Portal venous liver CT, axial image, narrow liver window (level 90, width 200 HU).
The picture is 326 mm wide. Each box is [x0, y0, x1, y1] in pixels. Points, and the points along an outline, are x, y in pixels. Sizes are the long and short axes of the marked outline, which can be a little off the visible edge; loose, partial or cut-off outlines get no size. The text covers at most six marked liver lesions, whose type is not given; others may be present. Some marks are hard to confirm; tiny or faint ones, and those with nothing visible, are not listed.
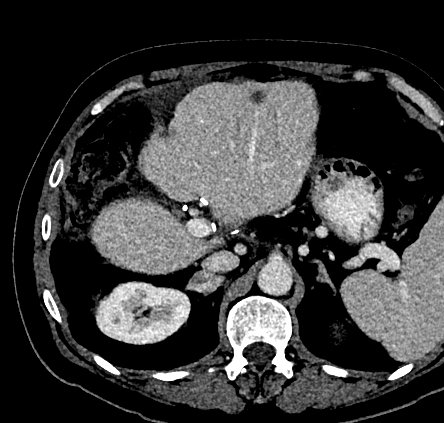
Description: Hypoattenuating lesion in the left liver lobe. It is larger on the slices above. Its attenuation is about 40 HU; the adjacent liver is about 105 HU. It is well defined. Position: (256, 96).
Conclusion: Hypoattenuating lesion in the left liver lobe on this slice.